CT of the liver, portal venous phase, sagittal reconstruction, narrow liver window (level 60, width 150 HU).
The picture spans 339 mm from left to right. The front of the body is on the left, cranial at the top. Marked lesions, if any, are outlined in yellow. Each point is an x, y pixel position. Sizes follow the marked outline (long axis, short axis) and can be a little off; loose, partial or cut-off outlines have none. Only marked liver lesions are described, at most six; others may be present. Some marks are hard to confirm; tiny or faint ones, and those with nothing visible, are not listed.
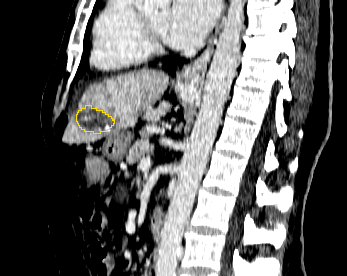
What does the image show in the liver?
There is a hypoattenuating, poorly enhancing mass in the left lobe, measuring about 36 x 24 mm.
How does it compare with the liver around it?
It measures about 40 HU against about 80 HU in the liver around it.